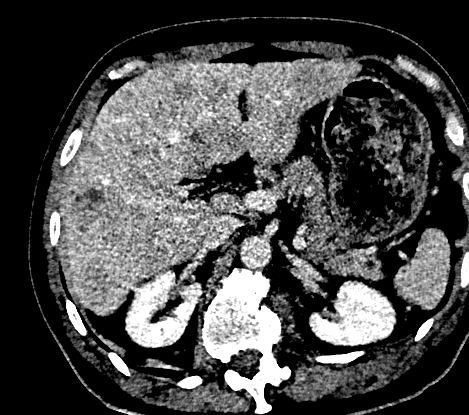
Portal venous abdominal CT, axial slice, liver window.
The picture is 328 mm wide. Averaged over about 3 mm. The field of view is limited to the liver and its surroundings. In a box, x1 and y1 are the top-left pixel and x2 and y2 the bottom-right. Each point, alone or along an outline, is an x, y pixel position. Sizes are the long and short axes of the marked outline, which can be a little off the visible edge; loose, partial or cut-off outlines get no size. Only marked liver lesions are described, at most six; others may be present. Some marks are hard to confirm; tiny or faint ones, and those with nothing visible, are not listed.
FINDINGS: This slice shows at least four marked liver lesions. (1) Large lesion with heterogeneous enhancement, in the right hepatic lobe, at (115, 222). (2) Faintly hypoattenuating mass lesion mostly in the left hepatic lobe, at (206, 146). (3) Slightly hypoattenuating focal lesion, in the right lobe, at (96, 284). (4) Hypoattenuating focal lesion, 19 x 15 mm, in the left hepatic lobe, within x1=172 y1=80 x2=197 y2=100. Lesion 1 ranges from about 45 to 110 HU. It may consist of adjoining lesions.
Impression: Multiple liver lesions in both lobes.